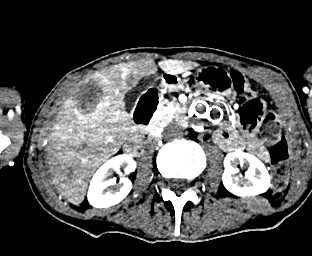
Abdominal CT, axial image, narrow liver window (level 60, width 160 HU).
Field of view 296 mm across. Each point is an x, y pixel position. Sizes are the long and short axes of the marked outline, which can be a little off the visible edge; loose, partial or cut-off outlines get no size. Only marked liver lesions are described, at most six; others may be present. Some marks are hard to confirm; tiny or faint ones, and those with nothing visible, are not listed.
On this image: This slice shows two marked liver lesions. (1) Hypoattenuating lesion, 35 x 28 mm, in the right liver lobe, at (87, 96). (2) Hypoattenuating focal lesion, 14 x 12 mm, in the liver, at (130, 80). Lesion 1 is hypoattenuating to the liver parenchyma by about 40 HU (55 versus 95 HU).
Conclusion: Multiple liver lesions, up to 3.5 cm here.